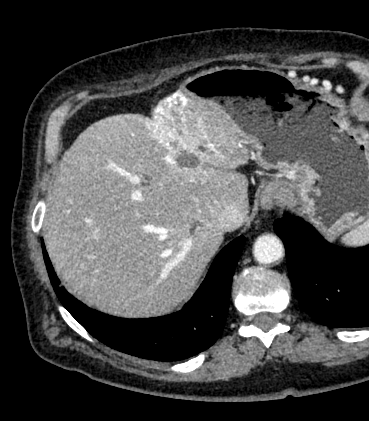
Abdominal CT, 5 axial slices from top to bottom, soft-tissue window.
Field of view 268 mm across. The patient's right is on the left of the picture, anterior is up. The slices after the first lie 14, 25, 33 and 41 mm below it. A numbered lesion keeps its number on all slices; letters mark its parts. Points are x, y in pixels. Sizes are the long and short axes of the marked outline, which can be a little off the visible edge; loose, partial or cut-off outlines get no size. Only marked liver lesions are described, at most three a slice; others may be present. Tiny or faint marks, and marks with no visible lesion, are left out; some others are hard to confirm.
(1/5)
(1) This slice shows a hypoattenuating lesion in the liver, about 16 x 11 mm. It is well circumscribed.
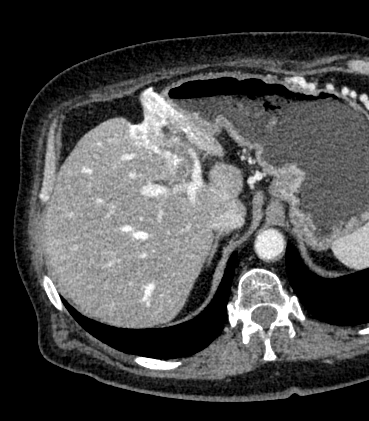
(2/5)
(2) A hypoattenuating lesion is seen in the liver. Its attenuation is about 80 HU; the adjacent liver is about 105 HU. It lies at (178, 138).
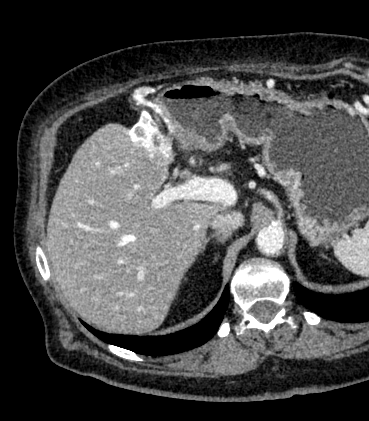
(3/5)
(3) A hyperattenuating focal lesion is seen in the liver. It is hyperattenuating to the liver parenchyma by about 80 HU (175 versus 95 HU). Its attenuation is heterogeneous. It lies at (143, 132).
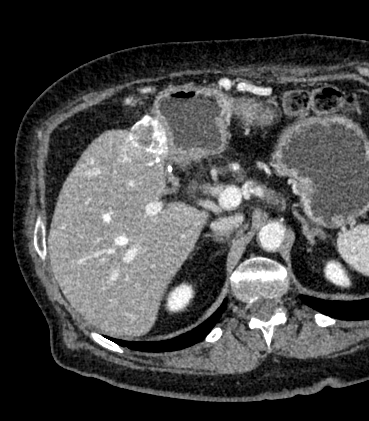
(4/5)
(3) A heterogeneous lesion is seen in the liver, abutting the liver capsule. It is heterogeneous, ranging from about 50 to 215 HU. It lies at (146, 134).
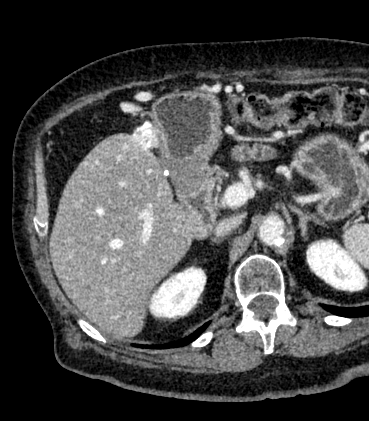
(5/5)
(3) A hyperattenuating focal lesion is seen in the liver. Its attenuation is about 180 HU; the adjacent liver is about 85 HU. It lies at (144, 135).
Impression: The scan holds three marked liver lesions.